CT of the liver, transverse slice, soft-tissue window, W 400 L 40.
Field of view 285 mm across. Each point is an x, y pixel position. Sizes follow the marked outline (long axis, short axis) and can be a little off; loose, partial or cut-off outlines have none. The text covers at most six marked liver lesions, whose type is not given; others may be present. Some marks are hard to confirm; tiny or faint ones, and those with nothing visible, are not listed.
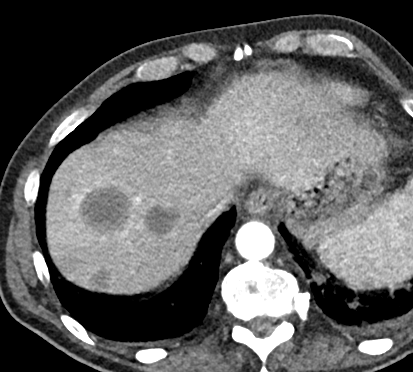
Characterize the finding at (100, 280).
Hypoattenuating focal lesion in the right liver lobe, posteriorly, subcapsular, about 1.5 x 1.3 cm. It measures about 50 HU against about 100 HU in the liver around it.
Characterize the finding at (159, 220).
Hypoattenuating focal lesion in the right hepatic lobe, about 2.5 x 2.1 cm. Its attenuation is about 30 HU; the adjacent liver is about 100 HU. It is well circumscribed.
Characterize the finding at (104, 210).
Rounded hypoattenuating mass lesion in the right liver lobe, about 3.5 x 3.1 cm. It measures about 40 HU against about 115 HU in the liver around it.